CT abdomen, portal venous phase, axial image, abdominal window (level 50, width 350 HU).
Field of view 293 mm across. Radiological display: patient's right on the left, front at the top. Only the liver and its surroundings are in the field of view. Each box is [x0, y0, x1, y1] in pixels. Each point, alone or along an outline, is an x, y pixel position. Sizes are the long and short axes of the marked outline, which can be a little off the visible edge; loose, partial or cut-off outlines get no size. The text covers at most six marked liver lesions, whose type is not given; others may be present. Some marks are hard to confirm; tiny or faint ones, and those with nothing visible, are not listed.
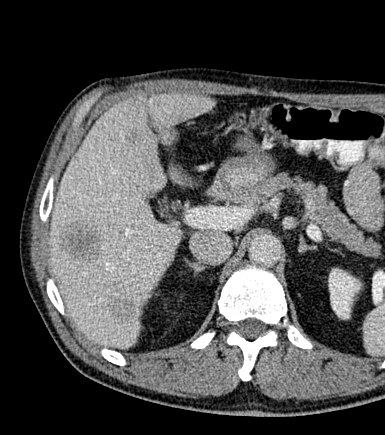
This slice shows three marked liver lesions. (1) Round hypoattenuating lesion, 34 by 28 mm, in the right lobe, within [59, 222, 100, 260]. (2) Hypoattenuating lesion, 22 by 17 mm, in the right hepatic lobe, toward the back, within [108, 297, 135, 321]. (3) Hypoattenuating lesion in the right lobe, toward the front, at (133, 137). It is larger on the slices below. Lesion 1 measures about 70 HU against about 110 HU in the liver around it.